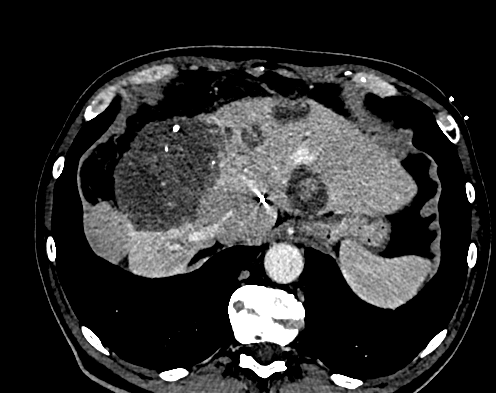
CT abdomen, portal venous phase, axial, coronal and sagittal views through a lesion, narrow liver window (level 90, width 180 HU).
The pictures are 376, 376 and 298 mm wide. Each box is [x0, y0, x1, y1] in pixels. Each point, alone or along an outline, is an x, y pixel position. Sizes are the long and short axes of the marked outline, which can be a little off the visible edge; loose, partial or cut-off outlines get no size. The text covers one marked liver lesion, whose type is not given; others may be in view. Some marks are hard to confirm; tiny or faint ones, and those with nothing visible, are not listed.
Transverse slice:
A hypoattenuating lesion is seen in the left liver lobe; it measures about 19 x 17 mm on this slice. It is hypoattenuating to the liver parenchyma by about 35 HU (65 versus 100 HU). Its bounding box is [241, 124, 263, 147].
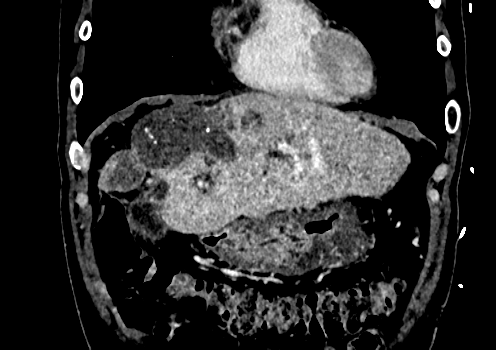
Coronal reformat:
18 x 17 mm. Its bounding box is [241, 110, 262, 130].
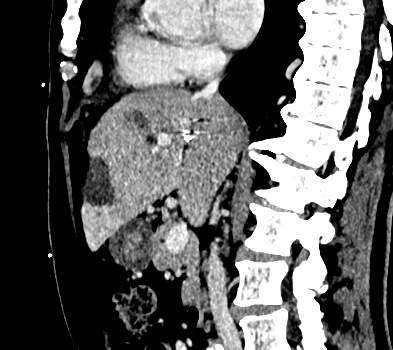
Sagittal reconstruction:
18 x 16 mm. Location on the image: [125, 110, 147, 130].
Summary: The lesion has a longest axial diameter of 19 mm over all slices, spans 16 mm from top to bottom and holds about 2.6 mL.